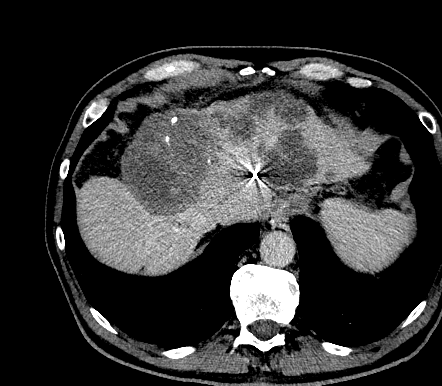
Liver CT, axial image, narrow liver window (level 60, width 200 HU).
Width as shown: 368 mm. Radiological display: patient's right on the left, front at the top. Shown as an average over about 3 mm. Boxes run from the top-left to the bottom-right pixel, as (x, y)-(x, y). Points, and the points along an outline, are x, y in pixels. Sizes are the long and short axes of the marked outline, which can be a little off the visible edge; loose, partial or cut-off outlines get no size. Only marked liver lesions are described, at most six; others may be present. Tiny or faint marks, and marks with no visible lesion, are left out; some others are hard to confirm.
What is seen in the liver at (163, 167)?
Large hypoattenuating mass in the liver. Its attenuation is about 35 HU; the adjacent liver is about 80 HU. It could be a cluster of lesions or two adjacent lesions that have merged. It contains markedly hyperattenuating material (over 500 HU) at (174, 119).
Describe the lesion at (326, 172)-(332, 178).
Hypoattenuating lesion in the left liver lobe, about 0.6 cm. It is too small to characterize.